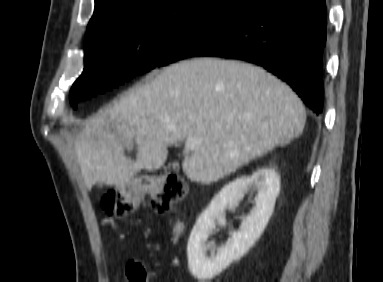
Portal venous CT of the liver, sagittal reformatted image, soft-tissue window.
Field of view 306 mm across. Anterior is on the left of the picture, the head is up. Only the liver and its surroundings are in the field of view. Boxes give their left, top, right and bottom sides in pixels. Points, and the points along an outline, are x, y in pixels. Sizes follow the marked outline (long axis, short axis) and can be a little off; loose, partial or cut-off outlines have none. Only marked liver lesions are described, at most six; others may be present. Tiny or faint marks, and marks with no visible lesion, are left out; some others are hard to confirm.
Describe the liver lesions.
There is a hypoattenuating mass in the liver.
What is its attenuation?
Its attenuation is about 70 HU; the adjacent liver is about 90 HU.
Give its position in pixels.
Location on the image: (114, 131).